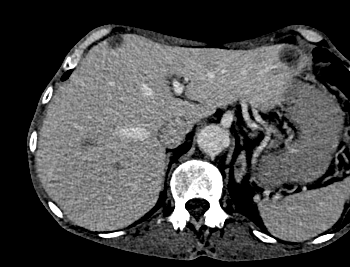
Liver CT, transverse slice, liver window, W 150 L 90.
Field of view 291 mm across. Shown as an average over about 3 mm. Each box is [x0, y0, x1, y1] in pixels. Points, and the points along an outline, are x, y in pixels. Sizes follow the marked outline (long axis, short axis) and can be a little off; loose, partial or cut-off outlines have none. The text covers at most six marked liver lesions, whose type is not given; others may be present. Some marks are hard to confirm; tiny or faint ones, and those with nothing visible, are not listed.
On this image: Three focal liver lesions are marked on this slice. (1) Rounded hypoattenuating lesion, 2.0 x 1.7 cm, in the left liver lobe, outline 286,46 294,47 300,53 299,62 297,67 295,68 289,67 282,62 279,58 279,53 281,49. (2) Hypoattenuating lesion, 1.4 x 1.2 cm, in the liver, outline 113,35 120,35 122,37 123,42 119,47 112,48 108,45 108,39. (3) Hypoattenuating lesion in the right liver lobe, at (88, 142). It is larger on the slices above. Lesion 1 is hypoattenuating to the liver parenchyma by about 40 HU (50 versus 90 HU).
Summary: Three liver lesions in both lobes, the largest 2.0 cm on this slice. All are hypoattenuating to the liver.